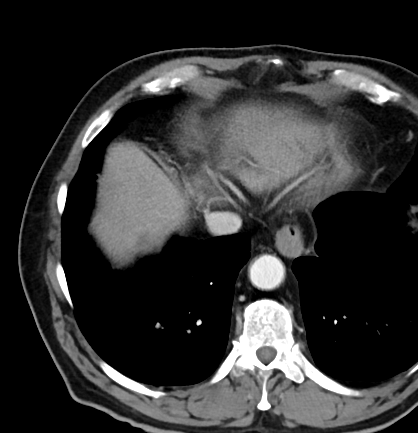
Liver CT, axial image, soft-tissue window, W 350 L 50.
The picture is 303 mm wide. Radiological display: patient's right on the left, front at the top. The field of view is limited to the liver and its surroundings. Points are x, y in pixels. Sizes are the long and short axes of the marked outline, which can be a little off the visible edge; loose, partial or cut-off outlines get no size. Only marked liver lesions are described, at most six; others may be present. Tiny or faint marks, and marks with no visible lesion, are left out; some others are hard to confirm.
FINDINGS: A hypoattenuating focal lesion is seen in the right hepatic lobe. It is larger on the slices below. Position: (143, 241).
IMPRESSION: Hypoattenuating focal lesion in the right hepatic lobe.